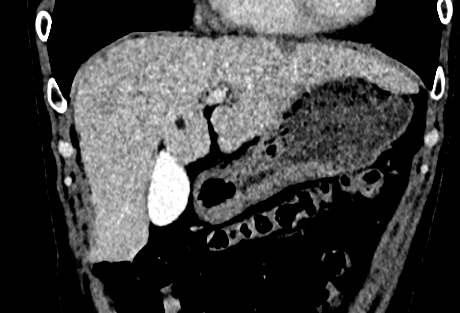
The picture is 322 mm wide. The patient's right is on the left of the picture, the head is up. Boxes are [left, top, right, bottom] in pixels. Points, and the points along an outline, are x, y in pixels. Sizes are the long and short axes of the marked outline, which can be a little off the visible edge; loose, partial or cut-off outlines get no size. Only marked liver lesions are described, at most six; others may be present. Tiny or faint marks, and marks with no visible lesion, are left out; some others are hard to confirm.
Abdominal CT, coronal reformatted image, narrow liver window (level 80, width 160 HU).
Description: Two marked liver lesions are seen on this plane. (1) Rounded hypoattenuating focal lesion, 1.2 x 1.0 cm, in the left lobe, outline 282,40 293,41 295,44 295,49 293,52 282,52 279,45 280,41. (2) 0.9 x 0.6 cm hypoattenuating lesion in the liver, outline 178,117 182,117 184,120 185,126 183,129 180,129 177,126 176,120. Lesion 1 measures about 60 HU against about 100 HU in the liver around it.
Conclusion: Multiple liver lesions, up to 1.2 cm here.